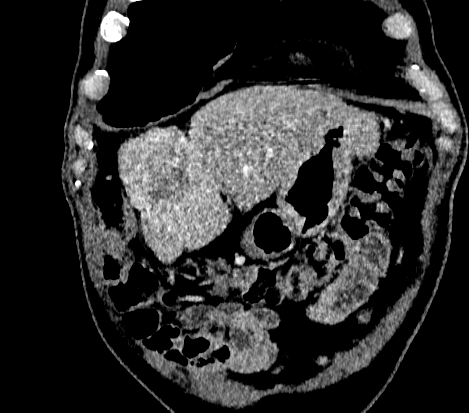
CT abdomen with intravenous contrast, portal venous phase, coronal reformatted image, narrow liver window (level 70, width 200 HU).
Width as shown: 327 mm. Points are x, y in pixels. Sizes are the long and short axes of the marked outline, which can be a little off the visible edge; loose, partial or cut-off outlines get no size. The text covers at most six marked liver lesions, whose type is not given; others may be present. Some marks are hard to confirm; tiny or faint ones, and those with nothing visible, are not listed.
Faintly hypoattenuating mass lesion in the liver. It is hypoattenuating to the liver parenchyma by about 15 HU (85 versus 100 HU). It enhances unevenly, from about 45 to 115 HU. Location on the image: (166, 180).